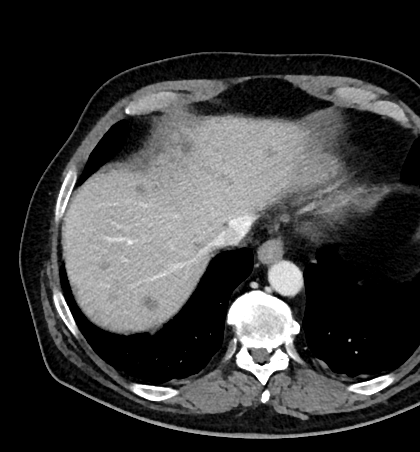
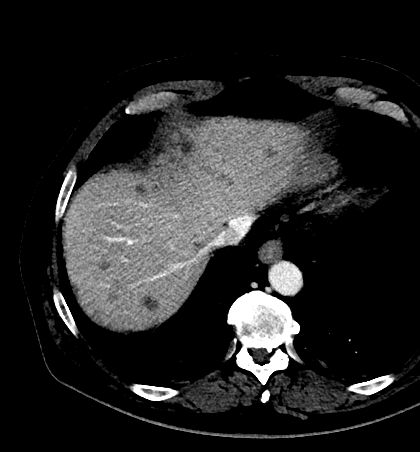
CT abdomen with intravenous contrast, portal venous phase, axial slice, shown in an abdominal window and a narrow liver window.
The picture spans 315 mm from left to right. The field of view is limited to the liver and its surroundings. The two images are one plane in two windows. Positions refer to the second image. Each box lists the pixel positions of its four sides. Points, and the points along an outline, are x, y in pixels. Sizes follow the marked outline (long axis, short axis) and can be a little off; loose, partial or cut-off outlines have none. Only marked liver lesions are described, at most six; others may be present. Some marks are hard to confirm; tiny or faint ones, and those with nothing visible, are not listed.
FINDINGS: This slice shows at least five marked liver lesions. (1) Hypoattenuating mass lesion in the liver, at (176, 146). (2) 13 by 10 mm oval poorly enhancing, hypoattenuating lesion in the right hepatic lobe, posteriorly, outline (147, 295) (153, 297) (157, 301) (158, 304) (155, 309) (151, 310) (143, 305) (142, 300). (3) Hypoattenuating focal lesion, 9 mm, in the left hepatic lobe, outline (268, 147) (272, 147) (276, 152) (271, 157) (265, 154) (265, 150). (4) Hypoattenuating lesion, 8 mm, in the right liver lobe, outline (139, 184) (141, 184) (145, 189) (143, 193) (140, 193) (136, 190) (136, 186). (5) 6 mm hypoattenuating lesion in the right liver lobe, outline (104, 262) (108, 265) (106, 268) (103, 269) (101, 268) (101, 264). Lesions 4 and 5 are too small to characterize. Lesion 1 measures about 70 HU against about 100 HU in the liver around it. It enhances only in part, measuring from about 35 to 95 HU.
Summary: Multiple liver lesions in both lobes. All are hypoattenuating to the liver.